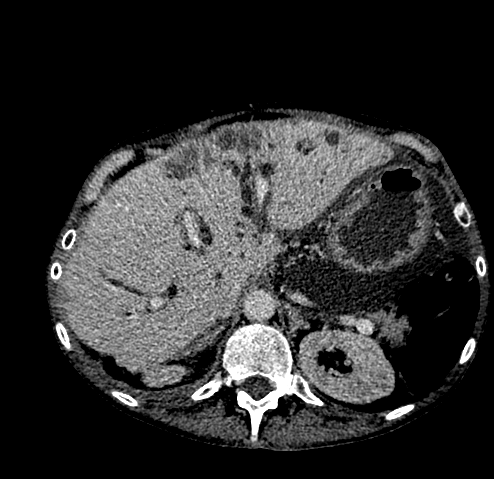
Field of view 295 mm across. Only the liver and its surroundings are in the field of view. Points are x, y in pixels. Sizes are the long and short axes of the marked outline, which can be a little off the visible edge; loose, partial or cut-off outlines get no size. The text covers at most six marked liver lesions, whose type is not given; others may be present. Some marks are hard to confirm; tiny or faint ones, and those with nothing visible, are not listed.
CT of the upper abdomen with intravenous contrast, portal venous phase, axial slice, liver window.
FINDINGS: This slice shows two marked liver lesions. (1) Hypoattenuating lesion mostly in the left hepatic lobe, 6.3 x 2.0 cm overall, at (188, 157). (2) Hypoattenuating lesion, 0.9 cm, in the left liver lobe, at (332, 138). Lesion 1 measures about 65 HU against about 100 HU in the liver around it. It may consist of adjoining lesions.
Summary: Multiple liver lesions in the left lobe, up to 6.3 cm here.